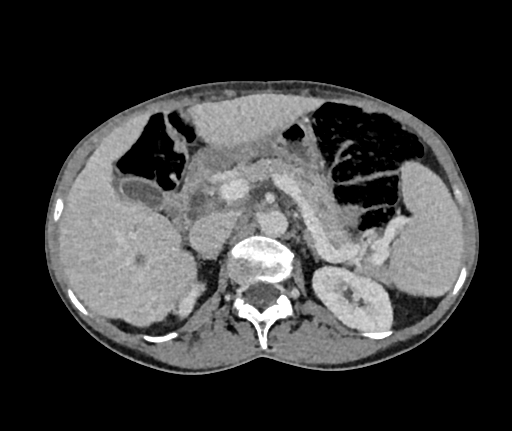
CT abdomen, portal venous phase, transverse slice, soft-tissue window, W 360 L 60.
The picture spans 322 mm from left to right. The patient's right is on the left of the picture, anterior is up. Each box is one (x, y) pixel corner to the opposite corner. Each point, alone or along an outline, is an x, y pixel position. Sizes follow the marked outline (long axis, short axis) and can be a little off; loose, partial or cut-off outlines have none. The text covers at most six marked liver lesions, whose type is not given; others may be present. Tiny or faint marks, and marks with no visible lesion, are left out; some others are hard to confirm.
- Findings: There is a hypoattenuating lesion in the right liver lobe. This slice passes near its upper end.
- Position: It lies at (139, 259).
- Impression: Hypoattenuating lesion in the right liver lobe on this slice.